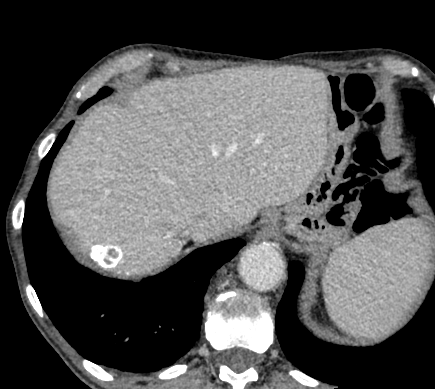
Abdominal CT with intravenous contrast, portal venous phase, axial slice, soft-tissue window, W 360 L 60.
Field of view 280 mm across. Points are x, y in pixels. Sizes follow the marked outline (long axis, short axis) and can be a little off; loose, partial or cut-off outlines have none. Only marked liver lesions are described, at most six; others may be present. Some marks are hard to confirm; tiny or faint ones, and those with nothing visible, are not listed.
Description: Oval hyperattenuating focal lesion in the right hepatic lobe, about 18 x 12 mm. It is hyperattenuating to the liver parenchyma by about 110 HU (225 versus 115 HU). A markedly hyperattenuating focus of over 500 HU lies within it.
Impression: Oval hyperattenuating focal lesion in the right hepatic lobe, 1.8 cm on this slice.